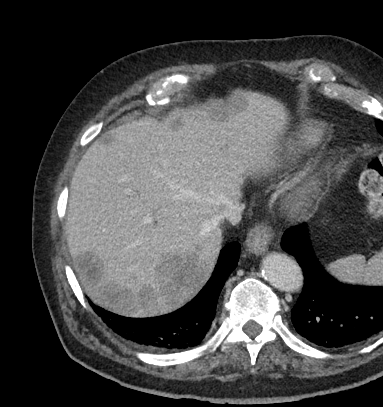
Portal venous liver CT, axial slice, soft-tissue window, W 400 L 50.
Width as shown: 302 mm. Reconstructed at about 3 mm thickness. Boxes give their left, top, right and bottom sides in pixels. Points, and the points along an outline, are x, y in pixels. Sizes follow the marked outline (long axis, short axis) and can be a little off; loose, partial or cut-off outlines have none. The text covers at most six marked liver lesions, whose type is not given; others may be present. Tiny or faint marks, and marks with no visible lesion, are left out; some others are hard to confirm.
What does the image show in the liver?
This slice shows four marked liver lesions. (1) Poorly enhancing, hypoattenuating lesion, 108 x 42 mm overall, in the right liver lobe, abutting the liver capsule, outline (195, 249) (210, 265) (201, 286) (174, 306) (158, 302) (151, 309) (134, 313) (97, 301) (74, 265) (78, 254) (93, 251) (103, 261) (107, 281) (128, 285) (135, 277) (139, 283) (151, 285) (163, 255). (2) 32 x 20 mm poorly enhancing, hypoattenuating lesion in the left hepatic lobe, subcapsular, outline (235, 92) (239, 92) (244, 96) (247, 102) (245, 108) (227, 120) (222, 121) (213, 119) (210, 116) (210, 101) (213, 98) (226, 97). (3) Rounded hypoattenuating, poorly enhancing lesion in the right lobe, anteriorly, at (107, 139). This slice passes near its upper end. (4) Hypoattenuating focal lesion, 9 x 7 mm, in the liver, outline (176, 119) (179, 119) (181, 124) (177, 128) (173, 128) (172, 124). Lesion 4 is too small to characterize.
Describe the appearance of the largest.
Lesion 1's attenuation is about 60 HU; the adjacent liver is about 100 HU. It could be a cluster of lesions or two adjacent lesions that have merged.